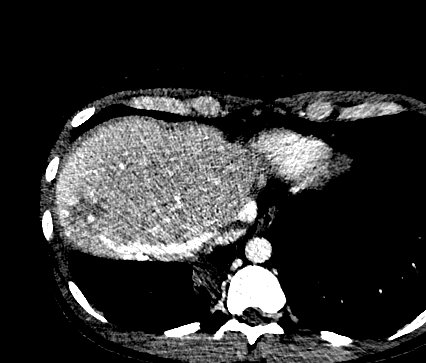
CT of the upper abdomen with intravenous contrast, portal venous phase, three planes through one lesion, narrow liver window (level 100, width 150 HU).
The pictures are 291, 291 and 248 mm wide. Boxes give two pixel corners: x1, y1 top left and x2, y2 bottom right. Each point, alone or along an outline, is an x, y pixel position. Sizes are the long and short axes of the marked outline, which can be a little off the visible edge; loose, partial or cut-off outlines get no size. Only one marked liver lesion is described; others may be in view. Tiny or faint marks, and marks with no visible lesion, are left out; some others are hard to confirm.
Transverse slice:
A hypoattenuating focal lesion is seen in the right lobe. It is hypoattenuating to the liver parenchyma by about 30 HU (90 versus 120 HU). Position: (82, 211).
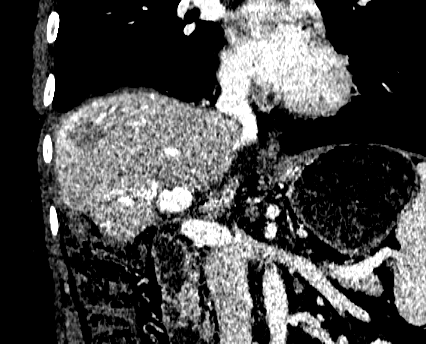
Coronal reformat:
Position: (84, 136).
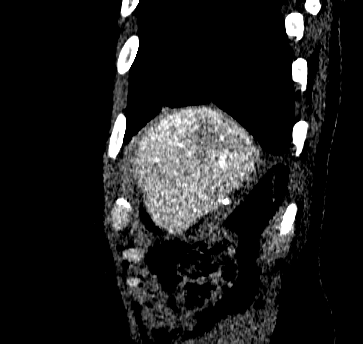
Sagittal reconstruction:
It lies at (212, 138).
Summary: Hypoattenuating focal lesion in the right lobe.